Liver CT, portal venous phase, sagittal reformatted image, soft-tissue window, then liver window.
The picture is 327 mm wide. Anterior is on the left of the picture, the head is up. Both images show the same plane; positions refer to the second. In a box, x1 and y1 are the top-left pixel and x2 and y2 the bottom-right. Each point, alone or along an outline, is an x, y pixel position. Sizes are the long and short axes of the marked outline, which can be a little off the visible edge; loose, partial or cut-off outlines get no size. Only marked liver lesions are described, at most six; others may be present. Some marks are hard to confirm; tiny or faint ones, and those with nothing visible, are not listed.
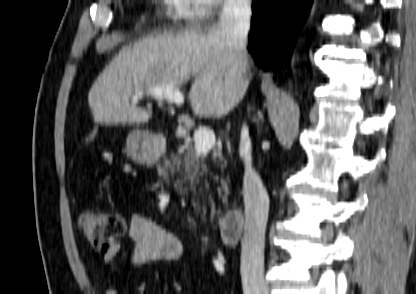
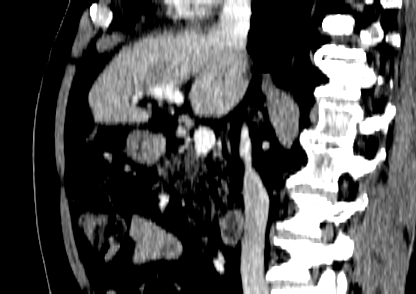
On this image: There is a hypoattenuating focal lesion in the left lobe, measuring about 22 by 18 mm. It is hypoattenuating to the liver parenchyma by about 20 HU (70 versus 90 HU). Location on the image: x1=148 y1=61 x2=175 y2=83.
Conclusion: Hypoattenuating focal lesion in the left lobe, up to 2.2 cm here.